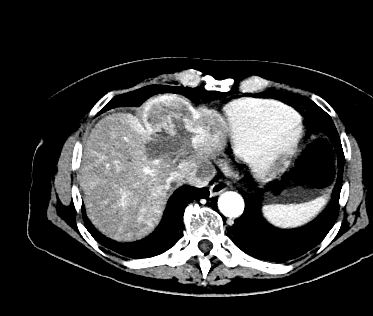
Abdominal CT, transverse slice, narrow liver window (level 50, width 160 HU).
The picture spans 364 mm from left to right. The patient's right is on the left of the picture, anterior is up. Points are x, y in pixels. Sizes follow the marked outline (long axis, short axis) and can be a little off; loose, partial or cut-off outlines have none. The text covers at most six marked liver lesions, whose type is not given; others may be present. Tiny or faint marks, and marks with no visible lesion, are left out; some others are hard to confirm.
- Findings: Two marked liver lesions are seen on this slice. (1) Large lobulated heterogeneous lesion, mainly in the left lobe, at (175, 127). (2) 3 mm hypoattenuating lesion in the liver, at (173, 184). At this size, lesion 2 is too small to characterize.
- Appearance: Lesion 1's attenuation is heterogeneous, from about 30 to 95 HU. It could be a cluster of lesions or two adjacent lesions that have merged.
- Impression: Multiple liver lesions.